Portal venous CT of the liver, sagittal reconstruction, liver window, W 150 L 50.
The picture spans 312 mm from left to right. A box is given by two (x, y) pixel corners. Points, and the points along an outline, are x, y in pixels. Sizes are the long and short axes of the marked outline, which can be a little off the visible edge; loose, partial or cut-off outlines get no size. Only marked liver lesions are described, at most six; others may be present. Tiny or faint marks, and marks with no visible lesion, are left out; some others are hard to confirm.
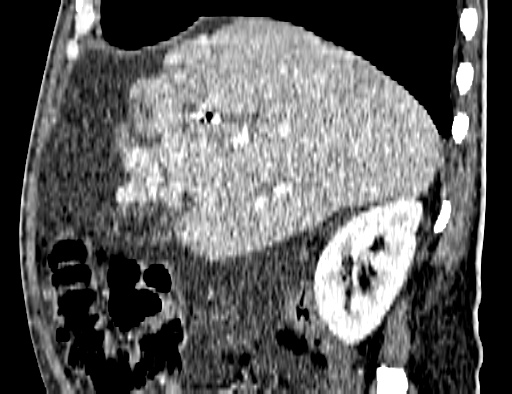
Description: At least two marked liver lesions are seen on this plane. (1) Large lesion with heterogeneous enhancement in the liver, at (160, 116). (2) Hypoattenuating lesion, 12 x 12 mm, in the liver, outline (180, 192) (194, 192) (194, 196) (196, 197) (194, 206) (180, 206) (180, 201) (178, 200). Lesion 1 ranges from about 40 to 105 HU. It may consist of adjoining lesions.
Conclusion: Multiple liver lesions.